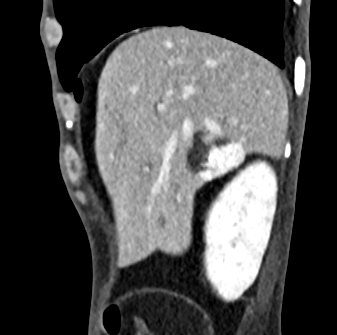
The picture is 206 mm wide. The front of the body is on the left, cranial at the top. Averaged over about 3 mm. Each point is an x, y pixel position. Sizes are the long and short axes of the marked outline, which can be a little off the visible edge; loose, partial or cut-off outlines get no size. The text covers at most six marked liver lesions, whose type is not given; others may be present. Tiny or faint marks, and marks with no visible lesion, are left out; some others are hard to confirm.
Portal venous liver CT, sagittal reformatted image, liver window.
Mass lesion with heterogeneous enhancement in the right hepatic lobe. It lies at (211, 161).